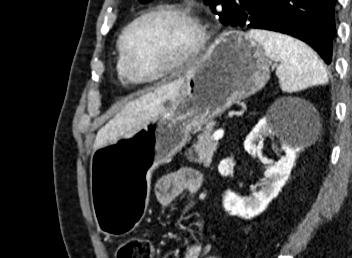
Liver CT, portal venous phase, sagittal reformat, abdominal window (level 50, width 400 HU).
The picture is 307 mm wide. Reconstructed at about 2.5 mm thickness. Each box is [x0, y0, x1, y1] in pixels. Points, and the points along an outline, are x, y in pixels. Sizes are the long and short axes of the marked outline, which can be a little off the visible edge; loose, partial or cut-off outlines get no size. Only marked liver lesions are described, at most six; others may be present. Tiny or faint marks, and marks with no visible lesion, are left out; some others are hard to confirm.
Description: There is a hypoattenuating focal lesion in the liver, measuring about 10 x 8 mm. Its attenuation is about 25 HU; the adjacent liver is about 145 HU. Location on the image: [163, 100, 172, 109].
Impression: Hypoattenuating focal lesion, 1.0 cm, in the liver.